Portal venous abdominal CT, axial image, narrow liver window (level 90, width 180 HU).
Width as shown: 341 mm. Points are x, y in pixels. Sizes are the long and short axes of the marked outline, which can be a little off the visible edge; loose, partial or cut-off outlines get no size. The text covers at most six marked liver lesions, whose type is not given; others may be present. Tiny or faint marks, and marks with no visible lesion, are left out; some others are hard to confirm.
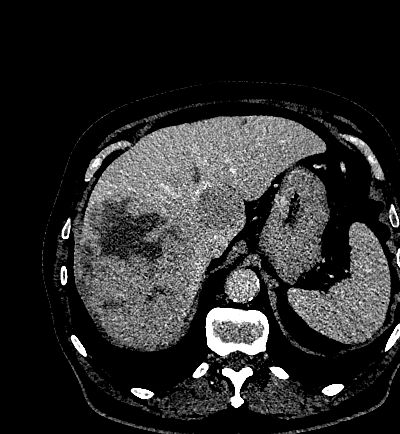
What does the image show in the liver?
This slice shows four marked liver lesions. (1) Large hypoattenuating mass, mostly in the right hepatic lobe, subcapsular, at (136, 269). (2) Round hypoattenuating mass lesion, 44 x 38 mm, mostly in the left hepatic lobe, at (219, 208). (3) 12 x 8 mm ovoid hypoattenuating, poorly enhancing focal lesion in the left liver lobe, at (196, 175). (4) Hypoattenuating lesion in the left lobe, at (243, 122). This slice passes near its lower end.
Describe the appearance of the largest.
Lesion 1 is hypoattenuating to the liver parenchyma by about 25 HU (70 versus 95 HU). It enhances only in part, measuring from about 20 to 100 HU.